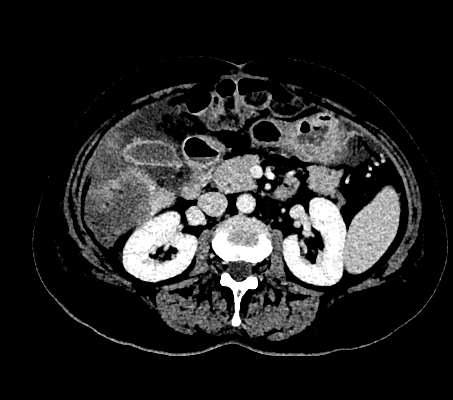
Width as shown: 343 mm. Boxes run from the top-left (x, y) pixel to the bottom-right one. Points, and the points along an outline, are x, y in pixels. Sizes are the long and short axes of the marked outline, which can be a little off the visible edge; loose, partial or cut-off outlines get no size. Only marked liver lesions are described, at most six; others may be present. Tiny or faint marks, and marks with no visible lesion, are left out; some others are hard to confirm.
CT abdomen, portal venous phase, axial slice, narrow liver window (level 60, width 150 HU).
FINDINGS: A hypoattenuating mass lesion is seen in the right liver lobe, subcapsular. This slice passes near its lower end. Its attenuation is about 40 HU; the adjacent liver is about 65 HU. It lies at (128, 204).
Summary: Hypoattenuating mass lesion in the right liver lobe on this slice.